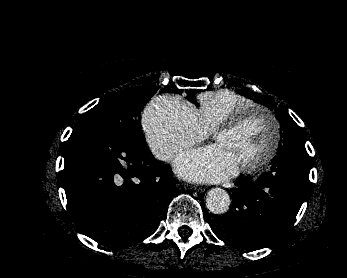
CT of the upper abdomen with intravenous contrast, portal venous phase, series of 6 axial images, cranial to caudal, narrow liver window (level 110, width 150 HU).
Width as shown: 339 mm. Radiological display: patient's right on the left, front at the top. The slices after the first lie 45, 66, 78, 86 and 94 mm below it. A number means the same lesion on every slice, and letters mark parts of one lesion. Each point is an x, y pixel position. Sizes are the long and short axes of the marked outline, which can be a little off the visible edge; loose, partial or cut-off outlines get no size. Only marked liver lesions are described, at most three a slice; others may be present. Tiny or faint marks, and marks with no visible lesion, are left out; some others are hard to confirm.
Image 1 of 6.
No liver lesion is outlined on this slice.
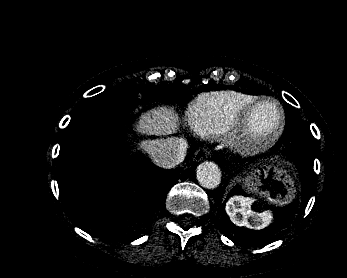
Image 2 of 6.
No marked lesion here.
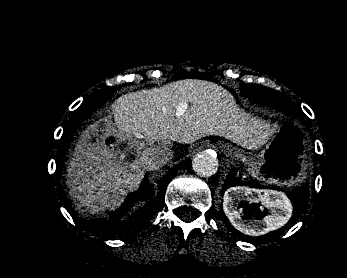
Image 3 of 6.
One marked liver lesion appears as two separate parts on this slice. (1a) Hypoattenuating part, mostly in the right hepatic lobe, at (123, 150). (1b) Hypoattenuating part in the right lobe, at (102, 125). Part 1a measures about 70 HU against about 95 HU in the liver around it. It enhances only in part, measuring from about 30 to 100 HU.
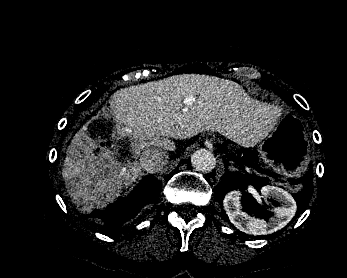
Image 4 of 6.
(1) This slice shows a lobulated hypoattenuating, poorly enhancing lesion mostly in the right hepatic lobe, about 5.9 x 2.9 cm overall. It measures about 45 HU against about 100 HU in the liver around it. It could be a cluster of lesions or two adjacent lesions that have merged.
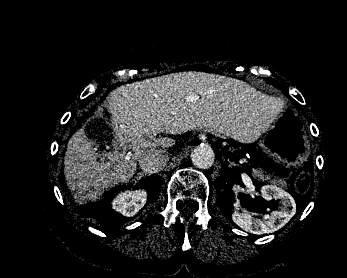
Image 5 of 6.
(1) There is a lobulated poorly enhancing, hypoattenuating mass in the right lobe. Its attenuation is about 35 HU; the adjacent liver is about 105 HU. Its outline is notched, as when neighboring lesions touch. Location on the image: (99, 129).
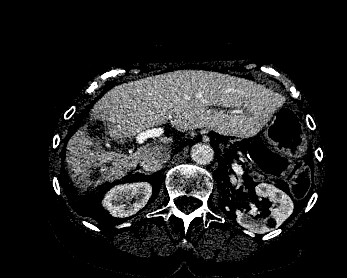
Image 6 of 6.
This slice shows two marked liver lesions. (1) Hypoattenuating, poorly enhancing lesion, in the right liver lobe, at (97, 129). It is larger on the slices above. (2) 1.3 x 1.2 cm hypoattenuating, poorly enhancing focal lesion in the right hepatic lobe, at (95, 174). Lesion 1 measures about 45 HU against about 100 HU in the liver around it.
Conclusion: Two marked liver lesions are seen on these slices in the right lobe.